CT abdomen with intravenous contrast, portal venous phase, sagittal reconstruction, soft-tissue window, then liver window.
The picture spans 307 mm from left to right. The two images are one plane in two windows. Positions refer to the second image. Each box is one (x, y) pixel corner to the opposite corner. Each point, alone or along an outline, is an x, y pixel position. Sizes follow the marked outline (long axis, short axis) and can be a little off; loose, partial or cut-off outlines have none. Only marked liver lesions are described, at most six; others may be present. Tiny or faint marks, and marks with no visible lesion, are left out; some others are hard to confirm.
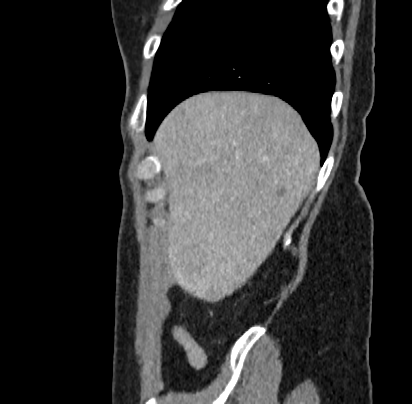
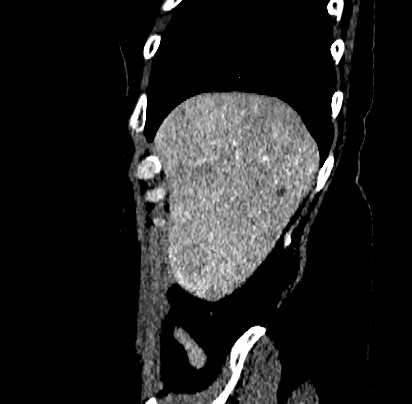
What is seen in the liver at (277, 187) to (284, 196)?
Hypoattenuating lesion in the right liver lobe, toward the back, about 0.8 x 0.6 cm. At this size it is too small to characterize.
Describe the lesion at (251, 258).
Faintly hypoattenuating lesion in the right hepatic lobe. Only its margin lies in this plane. It is hypoattenuating to the liver parenchyma by about 15 HU (85 versus 100 HU).
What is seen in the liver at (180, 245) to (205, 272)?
Heterogeneously enhancing lesion in the right lobe, about 2.2 x 2.0 cm.